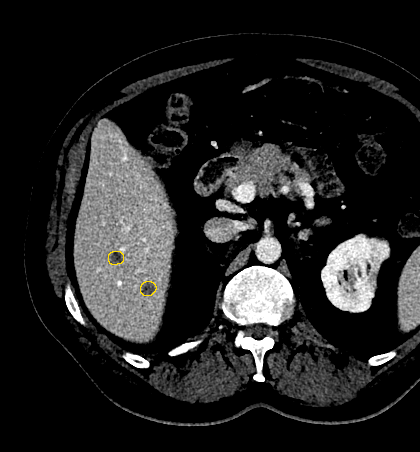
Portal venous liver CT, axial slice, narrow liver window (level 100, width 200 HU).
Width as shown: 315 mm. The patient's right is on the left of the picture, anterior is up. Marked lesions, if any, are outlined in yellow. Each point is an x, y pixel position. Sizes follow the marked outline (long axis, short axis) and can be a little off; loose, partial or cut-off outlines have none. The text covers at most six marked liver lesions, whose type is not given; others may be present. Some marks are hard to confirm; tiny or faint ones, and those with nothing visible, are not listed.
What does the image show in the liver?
Two focal liver lesions are marked on this slice. (1) Round poorly enhancing, hypoattenuating lesion, 11 x 10 mm, in the right liver lobe, at (148, 288). (2) 11 x 9 mm hypoattenuating, poorly enhancing focal lesion in the right liver lobe, at (116, 257).
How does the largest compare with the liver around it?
Lesion 1's attenuation is about 60 HU; the adjacent liver is about 115 HU. It is well defined.